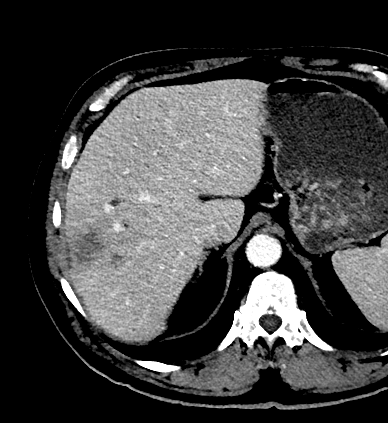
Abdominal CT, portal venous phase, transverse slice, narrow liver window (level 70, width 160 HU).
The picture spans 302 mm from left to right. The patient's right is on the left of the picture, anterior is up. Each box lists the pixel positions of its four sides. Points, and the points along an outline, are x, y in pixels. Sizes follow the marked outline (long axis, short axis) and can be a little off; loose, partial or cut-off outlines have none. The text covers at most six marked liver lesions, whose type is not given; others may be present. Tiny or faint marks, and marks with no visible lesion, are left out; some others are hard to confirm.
- Findings: Two marked liver lesions are seen on this slice. (1) Hypoattenuating lesion, in the right lobe, at (91, 246). (2) Hypoattenuating lesion, 6 mm, in the right lobe, within left=111, top=199, right=118, bottom=205. At this size, lesion 2 is too small to characterize.
- Appearance: Lesion 1 is hypoattenuating to the liver parenchyma by about 20 HU (65 versus 85 HU).
- Impression: Multiple liver lesions in the right lobe.